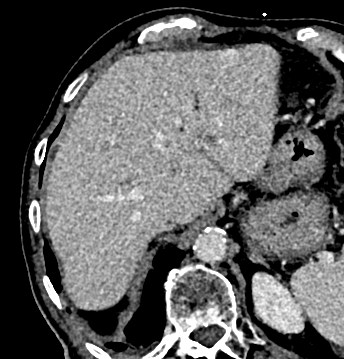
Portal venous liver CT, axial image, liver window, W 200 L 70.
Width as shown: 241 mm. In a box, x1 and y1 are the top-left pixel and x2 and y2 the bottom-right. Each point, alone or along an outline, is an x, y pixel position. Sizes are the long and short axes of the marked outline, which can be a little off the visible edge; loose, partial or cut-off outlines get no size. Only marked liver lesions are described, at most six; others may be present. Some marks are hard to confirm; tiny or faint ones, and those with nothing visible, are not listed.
Description: This slice shows an oval hyperattenuating focal lesion in the left hepatic lobe, about 15 by 11 mm. Its attenuation is about 115 HU; the adjacent liver is about 95 HU. Position: x1=220 y1=49 x2=239 y2=63.
Impression: Oval hyperattenuating focal lesion, 1.5 cm, in the left hepatic lobe.